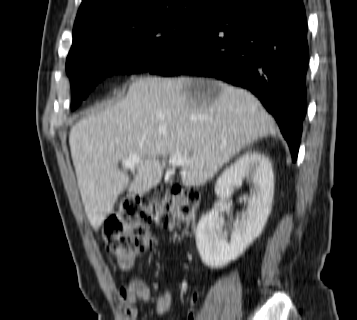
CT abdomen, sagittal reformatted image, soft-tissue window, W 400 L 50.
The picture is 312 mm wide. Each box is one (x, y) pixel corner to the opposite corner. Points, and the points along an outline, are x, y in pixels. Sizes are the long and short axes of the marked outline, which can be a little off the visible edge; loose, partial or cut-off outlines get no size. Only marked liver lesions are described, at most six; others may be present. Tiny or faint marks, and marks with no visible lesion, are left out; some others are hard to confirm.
- Findings: There is a rounded hypoattenuating mass in the right liver lobe, measuring about 36 x 32 mm.
- Appearance: Its attenuation is about 40 HU; the adjacent liver is about 110 HU. Its attenuation is heterogeneous, from about 15 to 80 HU.
- Position: Its bounding box is (181, 77) to (221, 110).
- Impression: Rounded hypoattenuating mass in the right liver lobe, 3.6 cm on this plane.